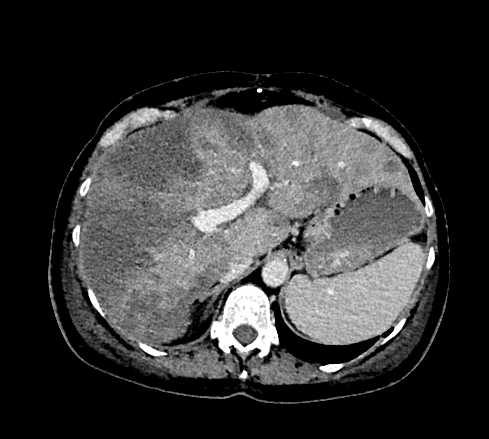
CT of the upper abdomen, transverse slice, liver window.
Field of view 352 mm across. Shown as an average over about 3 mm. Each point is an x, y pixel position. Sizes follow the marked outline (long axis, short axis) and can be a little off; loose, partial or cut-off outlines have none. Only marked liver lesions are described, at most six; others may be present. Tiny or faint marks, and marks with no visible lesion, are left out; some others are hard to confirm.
At least five marked liver lesions are seen on this slice. (1) Large hypoattenuating lesion, mostly in the right hepatic lobe, at (118, 244). (2) Hypoattenuating lesion in the left lobe, at (325, 190). (3) Lobulated hypoattenuating lesion, in the left liver lobe, at (238, 135). (4) Hypoattenuating focal lesion in the left liver lobe, at (277, 221). (5) 1.1 x 1.0 cm rounded hypoattenuating lesion in the left hepatic lobe, at (391, 166). Lesion 1 is hypoattenuating to the liver parenchyma by about 25 HU (30 versus 55 HU). Its outline is notched, as when neighboring lesions touch.